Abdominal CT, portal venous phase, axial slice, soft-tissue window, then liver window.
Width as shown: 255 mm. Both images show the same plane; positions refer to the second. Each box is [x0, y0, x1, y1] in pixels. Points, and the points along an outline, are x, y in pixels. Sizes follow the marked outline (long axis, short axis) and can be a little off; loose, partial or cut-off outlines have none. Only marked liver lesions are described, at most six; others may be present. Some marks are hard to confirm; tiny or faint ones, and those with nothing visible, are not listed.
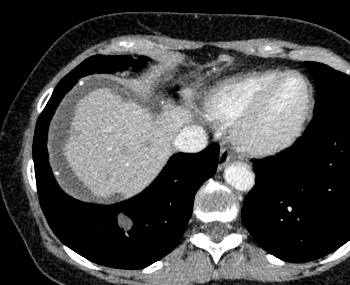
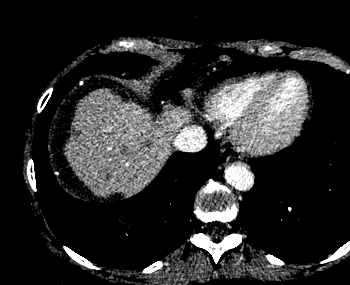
{"findings": "This slice shows two marked liver lesions. (1) Hypoattenuating focal lesion, 5 mm, in the right hepatic lobe, within [121, 147, 126, 153]. (2) Hypoattenuating focal lesion in the right lobe, at (77, 134). At this size, lesion 1 is too small to characterize.", "impression": "Two liver lesions in the right lobe on this slice."}